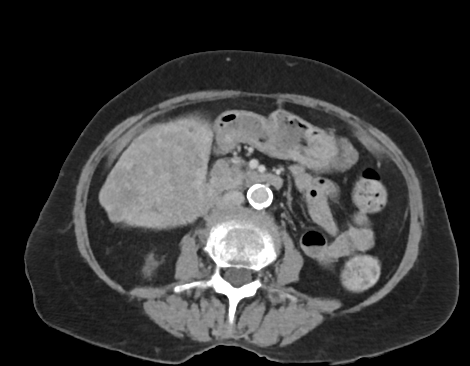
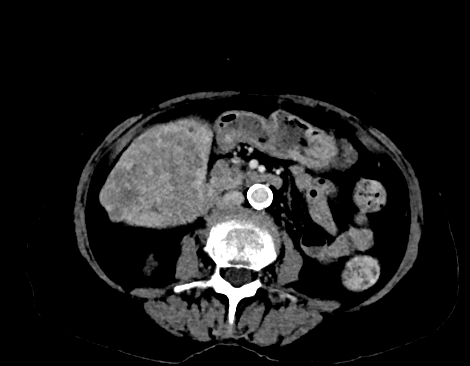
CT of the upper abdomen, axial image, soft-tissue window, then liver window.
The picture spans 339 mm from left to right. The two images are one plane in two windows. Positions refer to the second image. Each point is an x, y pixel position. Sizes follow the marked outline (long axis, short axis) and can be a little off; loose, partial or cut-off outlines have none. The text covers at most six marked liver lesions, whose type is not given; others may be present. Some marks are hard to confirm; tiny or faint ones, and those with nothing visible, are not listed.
Description: There is a lesion mostly in the right hepatic lobe, subcapsular, measuring about 8.6 x 6.7 cm.
IMPRESSION: Lesion mostly in the right hepatic lobe, up to 8.6 cm here.